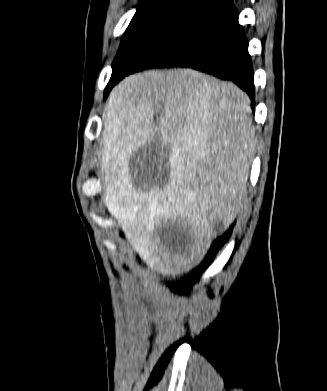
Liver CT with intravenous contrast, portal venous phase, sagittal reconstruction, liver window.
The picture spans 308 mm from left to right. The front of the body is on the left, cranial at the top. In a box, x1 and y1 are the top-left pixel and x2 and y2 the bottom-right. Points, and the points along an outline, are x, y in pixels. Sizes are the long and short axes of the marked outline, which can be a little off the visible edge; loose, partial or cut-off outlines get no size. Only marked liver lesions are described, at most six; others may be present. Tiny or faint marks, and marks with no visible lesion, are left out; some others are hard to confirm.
Findings: Three marked liver lesions are seen on this plane. (1) Large hypoattenuating lesion, in the right liver lobe, at (153, 121). (2) Hypoattenuating, poorly enhancing mass lesion in the right liver lobe, at (172, 240). (3) Poorly enhancing, hypoattenuating focal lesion, 14 by 12 mm, in the right lobe, outline 214,219 221,219 223,221 223,228 221,229 221,231 213,231 211,223.
IMPRESSION: Three liver lesions in the right lobe on this plane. All are hypoattenuating to the liver.